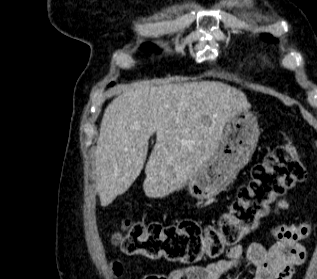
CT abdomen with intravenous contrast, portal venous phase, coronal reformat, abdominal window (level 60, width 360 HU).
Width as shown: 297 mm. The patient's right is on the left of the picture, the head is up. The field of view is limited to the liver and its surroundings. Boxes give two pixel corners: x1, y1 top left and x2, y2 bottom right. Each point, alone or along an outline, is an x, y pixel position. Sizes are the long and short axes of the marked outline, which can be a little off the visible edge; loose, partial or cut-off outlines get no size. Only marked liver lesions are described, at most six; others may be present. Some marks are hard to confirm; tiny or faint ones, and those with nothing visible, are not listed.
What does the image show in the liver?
A hypoattenuating focal lesion is seen in the left lobe; it measures about 13 x 9 mm on this plane.
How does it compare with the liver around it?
It is hypoattenuating to the liver parenchyma by about 35 HU (60 versus 95 HU).
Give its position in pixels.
Outline: 203,114 205,114 209,117 211,121 209,126 205,125 201,122 200,117.